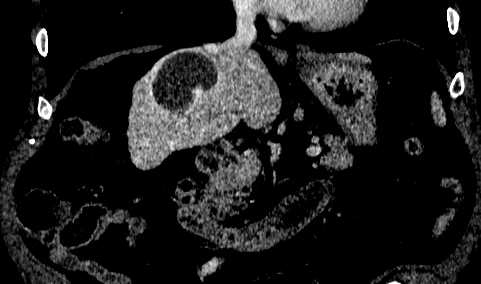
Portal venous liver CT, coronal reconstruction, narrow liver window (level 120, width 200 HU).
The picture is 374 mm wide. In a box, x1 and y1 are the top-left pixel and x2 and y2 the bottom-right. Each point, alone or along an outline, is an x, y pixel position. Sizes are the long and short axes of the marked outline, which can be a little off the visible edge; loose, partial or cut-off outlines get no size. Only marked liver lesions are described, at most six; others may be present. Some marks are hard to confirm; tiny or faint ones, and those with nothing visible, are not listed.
Findings: This plane shows a poorly enhancing, hypoattenuating mass in the liver, about 54 by 38 mm. Its attenuation is about 45 HU; the adjacent liver is about 135 HU. It is well circumscribed. It lies within x1=153 y1=51 x2=216 y2=111.
Conclusion: Poorly enhancing, hypoattenuating mass in the liver, 5.4 cm on this plane.